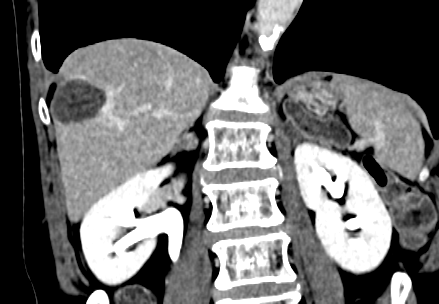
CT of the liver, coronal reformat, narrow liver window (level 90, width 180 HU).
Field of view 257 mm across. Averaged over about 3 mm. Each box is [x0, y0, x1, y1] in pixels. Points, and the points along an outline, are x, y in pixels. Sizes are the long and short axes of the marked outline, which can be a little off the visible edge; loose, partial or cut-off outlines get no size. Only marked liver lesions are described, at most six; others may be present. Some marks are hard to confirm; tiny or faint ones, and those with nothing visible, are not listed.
- Findings: There is a hypoattenuating mass in the right liver lobe, measuring about 3.0 x 2.5 cm.
- Appearance: It is hypoattenuating to the liver parenchyma by about 60 HU (50 versus 110 HU). Its margin is well defined.
- Position: It lies within [55, 80, 103, 124].
- Impression: Hypoattenuating mass in the right liver lobe, 3.0 cm on this plane.